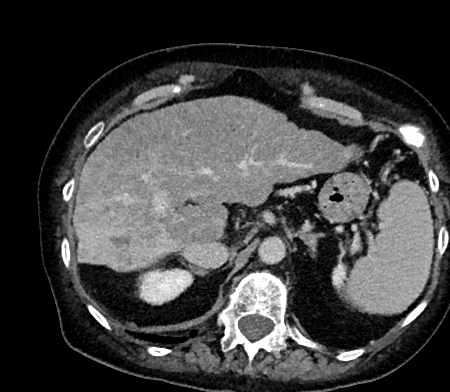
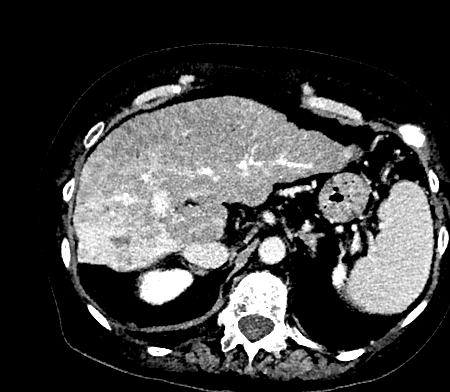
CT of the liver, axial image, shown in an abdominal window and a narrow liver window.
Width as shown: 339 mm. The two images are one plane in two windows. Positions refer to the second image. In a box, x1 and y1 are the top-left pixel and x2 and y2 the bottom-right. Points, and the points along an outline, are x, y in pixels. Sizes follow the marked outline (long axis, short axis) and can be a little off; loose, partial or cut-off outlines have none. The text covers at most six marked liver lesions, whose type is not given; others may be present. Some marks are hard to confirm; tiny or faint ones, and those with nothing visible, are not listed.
- Findings: One marked liver lesion appears as at least two separate parts on this slice. (1a) Hypoattenuating part, 14 by 8 mm, in the right liver lobe, within x1=111 y1=237 x2=128 y2=246. (1b) Hypoattenuating part, 7 by 5 mm, in the right liver lobe, within x1=124 y1=256 x2=131 y2=264.
- Appearance: Part 1a is hypoattenuating to the liver parenchyma by about 45 HU (55 versus 100 HU).